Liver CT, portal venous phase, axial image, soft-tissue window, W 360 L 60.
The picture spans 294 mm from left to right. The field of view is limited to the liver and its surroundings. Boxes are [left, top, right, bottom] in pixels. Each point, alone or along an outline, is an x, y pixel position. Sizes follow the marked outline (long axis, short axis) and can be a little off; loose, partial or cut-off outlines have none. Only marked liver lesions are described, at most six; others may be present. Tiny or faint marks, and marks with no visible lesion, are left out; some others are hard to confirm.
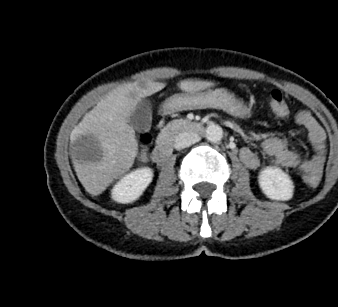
FINDINGS: Two focal liver lesions are marked on this slice. (1) 30 by 28 mm rounded poorly enhancing, hypoattenuating lesion in the right lobe, within [72, 134, 102, 164]. (2) 10 by 10 mm round hypoattenuating lesion in the liver, within [138, 80, 148, 89]. Lesion 1's attenuation is about 40 HU; the adjacent liver is about 100 HU.
IMPRESSION: Multiple liver lesions, up to 3.0 cm here.